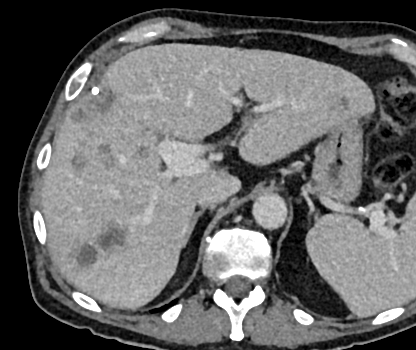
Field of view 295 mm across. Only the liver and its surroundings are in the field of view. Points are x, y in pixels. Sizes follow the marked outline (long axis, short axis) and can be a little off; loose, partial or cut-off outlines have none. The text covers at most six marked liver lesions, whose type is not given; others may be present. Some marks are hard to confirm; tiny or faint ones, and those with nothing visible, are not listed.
CT of the liver with intravenous contrast, portal venous phase, axial image, abdominal window (level 60, width 360 HU).
There are six marked areas on this slice; they are parts of four liver lesions. (1) Lobulated hypoattenuating lesion in the right hepatic lobe, posteriorly, at (112, 238). It is larger on the slices above. (2) 3.4 x 1.5 cm hypoattenuating mass in the right hepatic lobe, toward the front, at (102, 105). (3a) Hypoattenuating part, in the right hepatic lobe, at (109, 161). This slice passes near its upper end. (4) Hypoattenuating lesion, in the left lobe, at (338, 102). (3b) Round hypoattenuating part, in the right lobe, at (79, 161). This slice passes near its upper end. (3c) Hypoattenuating part in the right lobe, at (142, 152). It is larger on the slices below. Lesion 1 is hypoattenuating to the liver parenchyma by about 65 HU (40 versus 105 HU). It is partially enhancing, ranging from about 15 to 80 HU. It could be a cluster of lesions or two adjacent lesions that have merged.